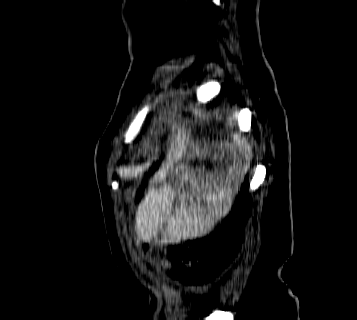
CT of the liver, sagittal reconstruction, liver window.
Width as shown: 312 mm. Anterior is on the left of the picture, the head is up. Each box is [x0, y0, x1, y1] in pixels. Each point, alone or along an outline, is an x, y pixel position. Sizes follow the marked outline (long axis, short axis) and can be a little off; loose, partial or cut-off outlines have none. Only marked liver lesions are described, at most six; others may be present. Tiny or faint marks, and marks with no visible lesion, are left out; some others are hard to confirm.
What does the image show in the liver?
This plane shows two marked areas that join into one lesion outside it. (1a) Large lobulated hypoattenuating part in the right liver lobe, at (209, 158). (1b) Hypoattenuating part, in the right hepatic lobe, at (188, 114).
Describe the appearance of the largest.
Part 1a's attenuation is about 70 HU; the adjacent liver is about 100 HU. Its attenuation is heterogeneous, from about 35 to 95 HU. It could be a cluster of lesions or two adjacent lesions that have merged.